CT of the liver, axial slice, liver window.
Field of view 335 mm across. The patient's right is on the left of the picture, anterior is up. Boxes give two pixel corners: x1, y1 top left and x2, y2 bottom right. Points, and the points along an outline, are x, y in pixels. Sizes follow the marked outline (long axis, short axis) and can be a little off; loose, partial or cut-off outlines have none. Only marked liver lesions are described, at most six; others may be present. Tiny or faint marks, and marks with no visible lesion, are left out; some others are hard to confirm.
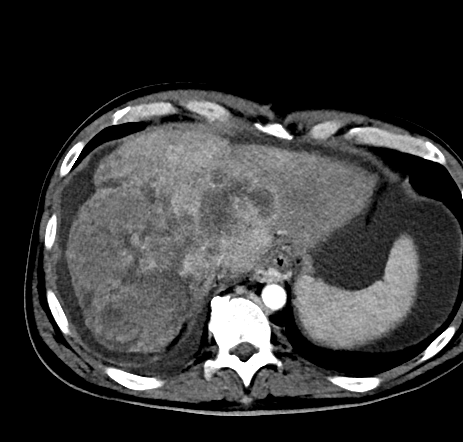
This slice shows a large slightly hypoattenuating mass lesion in the liver. It measures about 55 HU against about 70 HU in the liver around it. It may consist of adjoining lesions. It lies at (228, 206).